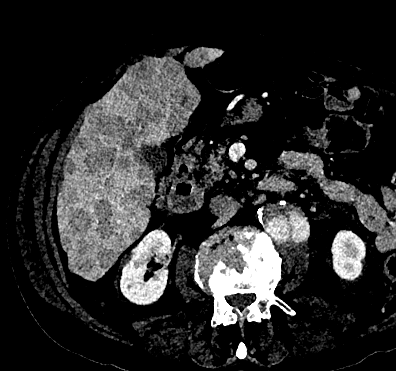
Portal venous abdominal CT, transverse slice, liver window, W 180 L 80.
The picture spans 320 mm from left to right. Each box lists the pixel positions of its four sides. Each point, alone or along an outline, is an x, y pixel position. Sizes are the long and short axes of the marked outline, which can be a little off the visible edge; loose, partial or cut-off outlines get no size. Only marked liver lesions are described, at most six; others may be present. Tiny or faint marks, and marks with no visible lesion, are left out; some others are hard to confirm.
On this image: One marked liver lesion appears as five separate parts on this slice. (1a) Large hypoattenuating part, mostly in the right hepatic lobe, at (157, 102). (1b) Large lobulated hypoattenuating part, in the right liver lobe, subcapsular, at (98, 224). (1c) Hypoattenuating part, 23 x 18 mm, in the right lobe, outline (144, 183) (148, 184) (152, 189) (151, 200) (144, 207) (132, 207) (127, 201) (128, 193) (135, 187). (1d) Hypoattenuating part, 17 x 11 mm, in the left liver lobe, subcapsular, outline (193, 51) (204, 51) (206, 53) (205, 59) (201, 60) (197, 64) (190, 64) (188, 62) (188, 55). (1e) 10 x 8 mm slightly hypoattenuating part in the right hepatic lobe, outline (64, 195) (72, 196) (72, 200) (70, 203) (66, 203) (63, 201) (61, 197). Part 1a is hypoattenuating to the liver parenchyma by about 25 HU (70 versus 95 HU). It may consist of adjoining lesions.